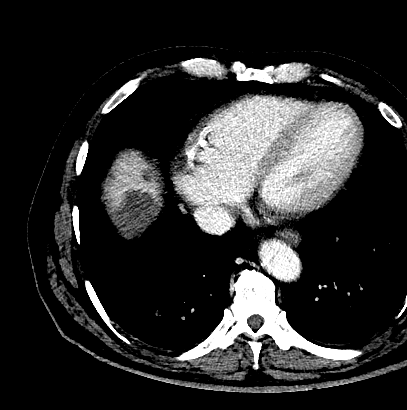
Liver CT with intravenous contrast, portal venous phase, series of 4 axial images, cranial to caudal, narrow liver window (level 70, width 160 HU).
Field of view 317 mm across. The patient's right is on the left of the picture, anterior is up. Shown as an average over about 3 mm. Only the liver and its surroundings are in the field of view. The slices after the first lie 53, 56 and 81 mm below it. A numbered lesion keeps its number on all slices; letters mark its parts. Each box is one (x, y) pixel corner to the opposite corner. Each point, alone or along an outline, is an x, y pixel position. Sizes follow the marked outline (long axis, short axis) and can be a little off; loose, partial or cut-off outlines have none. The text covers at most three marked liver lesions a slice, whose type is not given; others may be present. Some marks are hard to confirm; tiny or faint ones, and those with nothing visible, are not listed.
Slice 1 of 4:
This slice shows two marked liver lesions. (1) Round hypoattenuating, poorly enhancing lesion, in the right liver lobe, at (138, 210). This slice passes near its upper end. (2) Rounded poorly enhancing, hypoattenuating lesion, 10 x 9 mm, in the right hepatic lobe, within (142, 170) to (153, 180). Lesion 1 is hypoattenuating to the liver parenchyma by about 50 HU (40 versus 90 HU).
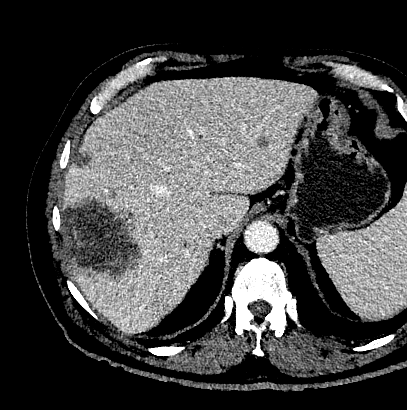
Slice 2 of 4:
Three focal liver lesions are marked on this slice. (1) Hypoattenuating, poorly enhancing mass, 69 x 52 mm, in the right hepatic lobe, within (63, 199) to (139, 276). (3) Poorly enhancing, hypoattenuating lesion, 16 x 12 mm, in the right lobe, within (71, 151) to (90, 167). (4) 10 x 9 mm round hypoattenuating, poorly enhancing lesion in the left hepatic lobe, within (257, 137) to (268, 147). Lesion 1 measures about 35 HU against about 95 HU in the liver around it.
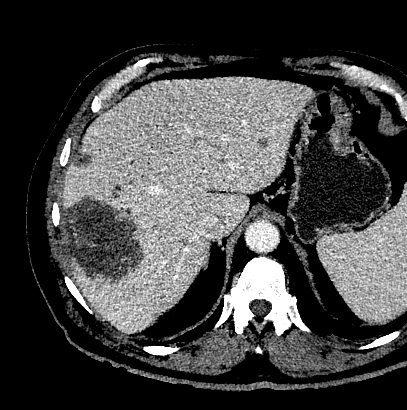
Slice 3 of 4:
Three marked liver lesions are seen on this slice. (1) 71 x 57 mm hypoattenuating lesion in the right liver lobe, within (62, 197) to (142, 281). (3) Poorly enhancing, hypoattenuating focal lesion, in the right hepatic lobe, at (80, 159). (4) 8 mm hypoattenuating lesion in the left hepatic lobe, within (258, 138) to (267, 147). Lesion 1's attenuation is about 30 HU; the adjacent liver is about 95 HU.
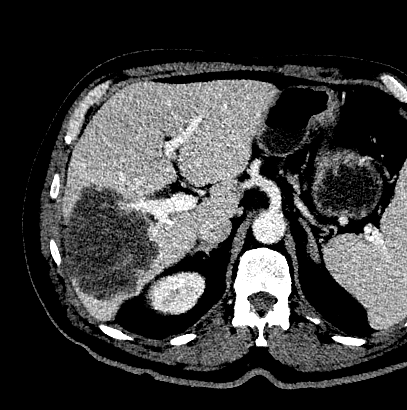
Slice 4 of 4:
(1) A hypoattenuating mass is seen in the right lobe; it measures about 90 x 74 mm on this slice. It measures about 30 HU against about 95 HU in the liver around it. Its bounding box is (61, 185) to (157, 299).
Conclusion: Four marked liver lesions are seen on these slices in both lobes. The largest spans 104 mm transverse, 90 mm anteroposterior and 132 mm craniocaudal, volume about 390 mL.